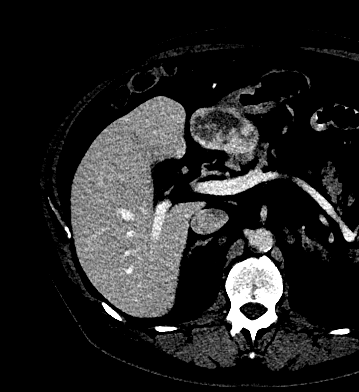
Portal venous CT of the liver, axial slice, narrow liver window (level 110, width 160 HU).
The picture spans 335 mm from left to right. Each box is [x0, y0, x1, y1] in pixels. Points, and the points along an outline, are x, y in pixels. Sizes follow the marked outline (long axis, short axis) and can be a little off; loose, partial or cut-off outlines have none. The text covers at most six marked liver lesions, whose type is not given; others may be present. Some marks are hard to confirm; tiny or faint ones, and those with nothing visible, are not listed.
Description: There is a large lobulated hypoattenuating lesion mostly in the left hepatic lobe. It is hypoattenuating to the liver parenchyma by about 50 HU (70 versus 120 HU). It shows heterogeneous contrast enhancement, from about 45 to 110 HU. Its outline is notched, as when neighboring lesions touch. It lies at (216, 125).
Summary: Large lobulated hypoattenuating lesion mostly in the left hepatic lobe.